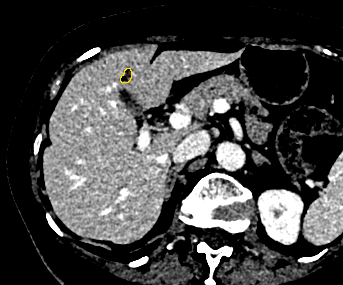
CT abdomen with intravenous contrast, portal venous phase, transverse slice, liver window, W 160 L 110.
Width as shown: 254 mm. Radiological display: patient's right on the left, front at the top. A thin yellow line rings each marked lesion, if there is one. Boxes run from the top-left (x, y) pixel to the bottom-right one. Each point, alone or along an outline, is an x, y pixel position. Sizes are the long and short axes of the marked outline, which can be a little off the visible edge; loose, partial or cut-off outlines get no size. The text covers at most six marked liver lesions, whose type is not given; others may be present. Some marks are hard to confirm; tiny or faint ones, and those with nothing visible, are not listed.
There is an oval hypoattenuating lesion in the liver, measuring about 10 by 6 mm.